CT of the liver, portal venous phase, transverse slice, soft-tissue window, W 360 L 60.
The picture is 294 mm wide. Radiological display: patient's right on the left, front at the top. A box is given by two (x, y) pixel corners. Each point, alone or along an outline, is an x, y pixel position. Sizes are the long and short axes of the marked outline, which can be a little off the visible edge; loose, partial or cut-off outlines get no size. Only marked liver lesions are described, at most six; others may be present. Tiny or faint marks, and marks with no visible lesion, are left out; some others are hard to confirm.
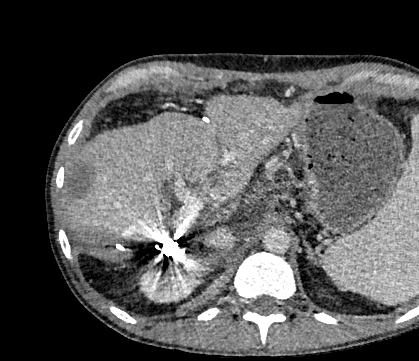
On this image: Two marked liver lesions are seen on this slice. (1) 30 x 20 mm ovoid hypoattenuating, poorly enhancing lesion in the right liver lobe, within (64, 160)-(95, 199). (2) Hypoattenuating, poorly enhancing lesion, in the liver, at (215, 177). This slice passes near its lower end. Lesion 1's attenuation is about 45 HU; the adjacent liver is about 90 HU.
IMPRESSION: Two liver lesions, the largest 3.0 cm on this slice.